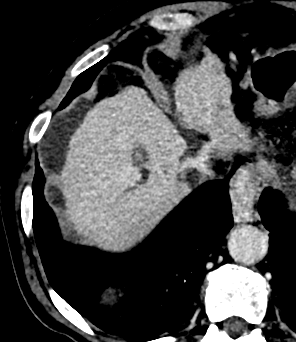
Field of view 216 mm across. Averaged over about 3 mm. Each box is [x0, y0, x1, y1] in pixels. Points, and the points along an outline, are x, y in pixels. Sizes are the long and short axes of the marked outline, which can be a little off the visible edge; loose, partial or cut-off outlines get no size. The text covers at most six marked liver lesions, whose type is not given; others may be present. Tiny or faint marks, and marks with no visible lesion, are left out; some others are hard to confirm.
Abdominal CT, axial image, liver window.
This slice shows a hypoattenuating lesion in the liver, about 15 x 12 mm. Its attenuation is about 55 HU; the adjacent liver is about 100 HU. Its edge follows 138,146 145,151 147,156 147,161 142,166 136,166 132,161 132,151 135,147.